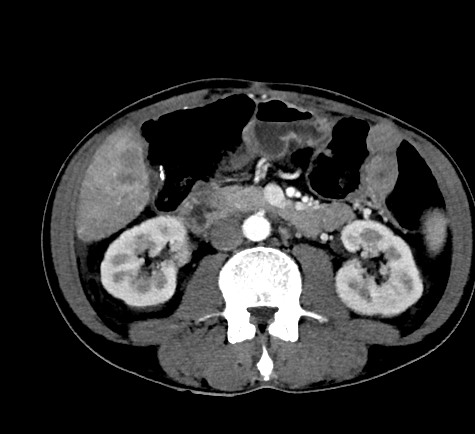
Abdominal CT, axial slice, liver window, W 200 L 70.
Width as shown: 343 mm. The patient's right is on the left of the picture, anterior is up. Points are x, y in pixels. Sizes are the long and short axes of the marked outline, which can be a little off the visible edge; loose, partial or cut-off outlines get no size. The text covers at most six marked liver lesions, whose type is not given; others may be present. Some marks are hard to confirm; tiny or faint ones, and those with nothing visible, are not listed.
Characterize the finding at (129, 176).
Faintly hypoattenuating lesion in the right hepatic lobe, about 1.5 x 1.2 cm. It is hypoattenuating to the liver parenchyma by about 15 HU (65 versus 80 HU).
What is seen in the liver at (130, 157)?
Faintly hypoattenuating lesion in the right liver lobe, about 1.1 x 0.9 cm. It measures about 65 HU against about 80 HU in the liver around it.